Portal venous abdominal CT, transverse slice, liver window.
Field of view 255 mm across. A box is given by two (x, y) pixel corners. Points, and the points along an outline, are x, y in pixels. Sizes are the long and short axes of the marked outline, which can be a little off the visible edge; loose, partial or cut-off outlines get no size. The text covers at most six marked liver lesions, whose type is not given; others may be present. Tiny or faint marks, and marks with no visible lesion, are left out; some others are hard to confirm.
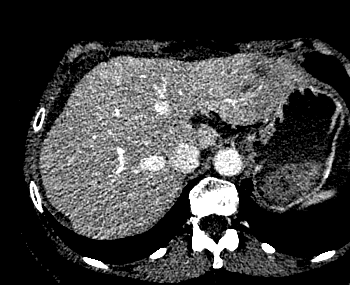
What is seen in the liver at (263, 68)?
Hypoattenuating focal lesion in the left lobe. It measures about 85 HU against about 105 HU in the liver around it.
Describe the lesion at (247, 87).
Hypoattenuating lesion in the left liver lobe, about 0.6 x 0.4 cm.